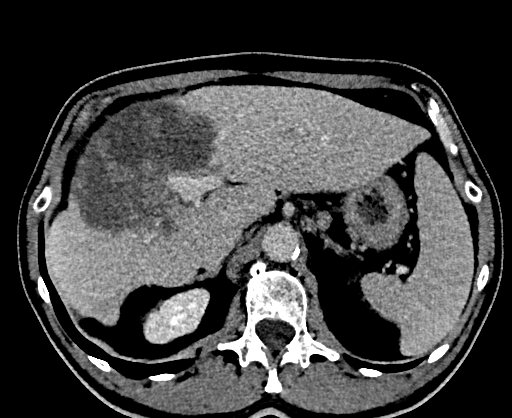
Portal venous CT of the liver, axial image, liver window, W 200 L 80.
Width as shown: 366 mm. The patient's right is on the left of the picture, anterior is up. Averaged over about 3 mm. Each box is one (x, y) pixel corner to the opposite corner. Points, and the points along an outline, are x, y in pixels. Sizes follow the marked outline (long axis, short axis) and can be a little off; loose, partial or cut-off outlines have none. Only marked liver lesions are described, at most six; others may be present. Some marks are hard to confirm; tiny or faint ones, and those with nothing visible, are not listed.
There is a hypoattenuating, poorly enhancing mass mostly in the right hepatic lobe, subcapsular, measuring about 114 by 78 mm. It measures about 40 HU against about 95 HU in the liver around it. Outline: 163,101 203,116 209,121 214,136 206,167 197,173 175,173 167,177 166,184 172,196 169,212 150,226 139,230 126,229 112,233 90,225 82,217 72,193 77,169 87,145 111,119 121,115 127,109.